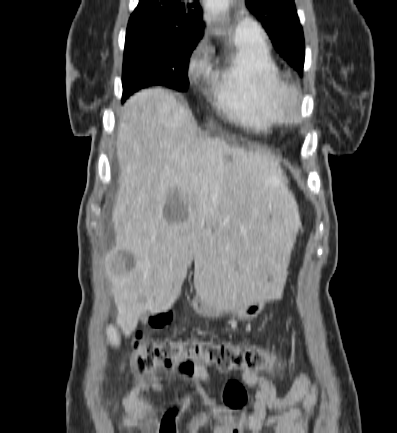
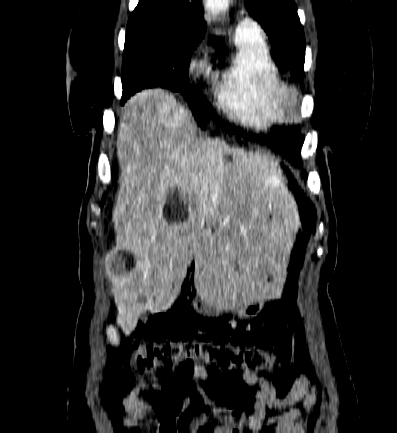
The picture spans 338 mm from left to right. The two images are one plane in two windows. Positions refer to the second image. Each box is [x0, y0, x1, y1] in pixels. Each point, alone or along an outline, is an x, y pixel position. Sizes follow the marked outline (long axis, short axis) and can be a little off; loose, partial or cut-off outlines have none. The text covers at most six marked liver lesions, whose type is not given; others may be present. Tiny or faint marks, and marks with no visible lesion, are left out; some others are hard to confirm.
Liver CT with intravenous contrast, portal venous phase, coronal reconstruction, shown in an abdominal window and a narrow liver window.
On this image: At least four marked liver lesions are seen on this plane. (1) 33 by 22 mm hypoattenuating, poorly enhancing mass lesion in the liver, within [163, 187, 188, 224]. (2) Hypoattenuating lesion, 25 by 20 mm, in the right hepatic lobe, within [109, 250, 134, 274]. (3) Hypoattenuating lesion, 8 mm, in the left lobe, within [224, 155, 232, 161]. (4) 7 mm hypoattenuating lesion in the right liver lobe, within [140, 296, 145, 302]. Lesions 3 and 4 are too small to characterize. Lesion 1 measures about 45 HU against about 100 HU in the liver around it.
Conclusion: Multiple liver lesions in both lobes, up to 3.3 cm here. All are hypoattenuating to the liver.